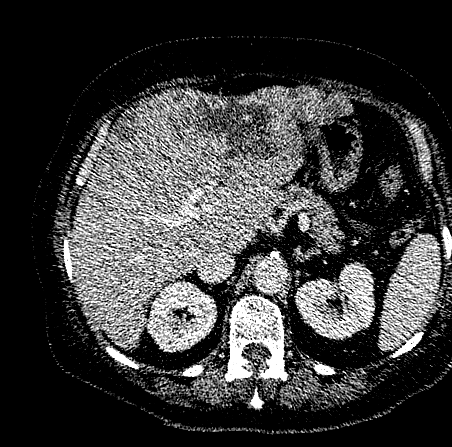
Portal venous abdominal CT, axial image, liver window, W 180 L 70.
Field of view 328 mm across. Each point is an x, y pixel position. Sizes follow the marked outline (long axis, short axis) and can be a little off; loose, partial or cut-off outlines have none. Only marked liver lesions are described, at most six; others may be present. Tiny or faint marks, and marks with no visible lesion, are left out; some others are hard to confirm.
Description: There are at least three marked areas on this slice; they are parts of at least two liver lesions. (1a) Large hypoattenuating, poorly enhancing part, mostly in the left hepatic lobe, at (241, 130). (1b) Slightly hypoattenuating part, mostly in the right hepatic lobe, at (113, 167). (2) Hypoattenuating lesion in the left lobe, at (295, 115). It is larger on the slices above. Part 1a measures about 45 HU against about 80 HU in the liver around it.
Conclusion: Multiple liver lesions in both lobes. All are hypoattenuating to the liver.